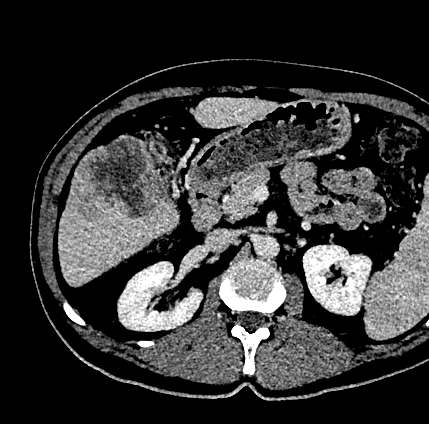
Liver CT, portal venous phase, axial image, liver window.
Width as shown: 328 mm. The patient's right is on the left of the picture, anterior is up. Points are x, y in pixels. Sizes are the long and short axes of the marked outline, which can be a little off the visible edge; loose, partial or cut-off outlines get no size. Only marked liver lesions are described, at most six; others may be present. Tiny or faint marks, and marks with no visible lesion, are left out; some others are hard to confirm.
Findings: There is a hypoattenuating mass mostly in the right hepatic lobe, subcapsular, measuring about 6.9 x 6.5 cm. Its attenuation is about 50 HU; the adjacent liver is about 85 HU. It enhances only in part, measuring from about 20 to 85 HU.
Summary: Hypoattenuating mass mostly in the right hepatic lobe, up to 6.9 cm here.